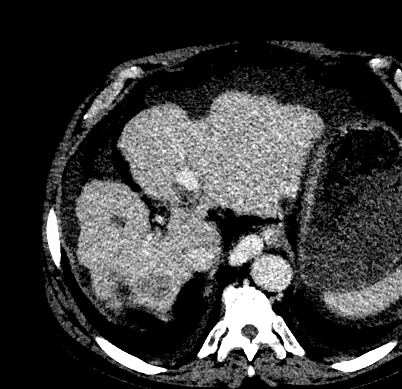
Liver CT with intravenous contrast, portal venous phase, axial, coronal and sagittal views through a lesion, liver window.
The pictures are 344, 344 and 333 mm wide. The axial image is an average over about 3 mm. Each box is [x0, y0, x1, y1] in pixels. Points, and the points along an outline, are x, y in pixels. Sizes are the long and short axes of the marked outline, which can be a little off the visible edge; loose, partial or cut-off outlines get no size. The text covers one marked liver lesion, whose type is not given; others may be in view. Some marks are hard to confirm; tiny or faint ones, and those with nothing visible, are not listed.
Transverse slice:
Round hypoattenuating lesion in the liver, about 12 x 11 mm. Its attenuation is about 20 HU; the adjacent liver is about 100 HU. It lies within [278, 197, 290, 211].
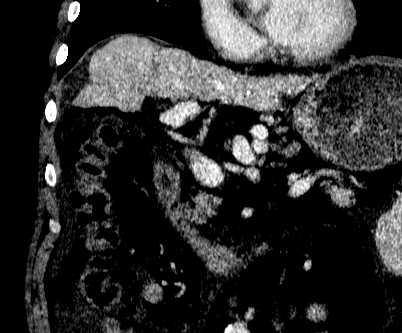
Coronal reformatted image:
12 x 11 mm. Position: [278, 92, 290, 104].
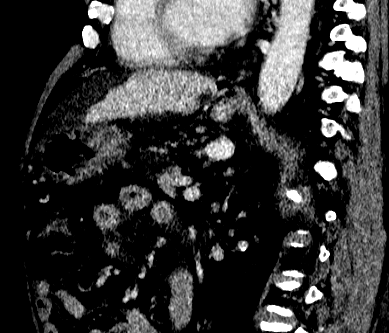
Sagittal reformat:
14 x 10 mm. Position: [197, 91, 211, 104].
Impression: Round hypoattenuating lesion in the liver.